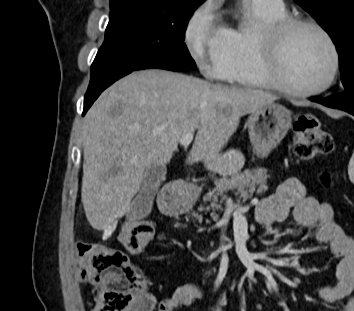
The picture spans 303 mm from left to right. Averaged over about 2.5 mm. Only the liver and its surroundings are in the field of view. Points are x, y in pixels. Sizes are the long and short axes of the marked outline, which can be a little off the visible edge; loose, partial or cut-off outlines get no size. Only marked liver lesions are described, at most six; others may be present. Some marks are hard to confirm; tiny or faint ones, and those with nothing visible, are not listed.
CT of the upper abdomen with intravenous contrast, portal venous phase, coronal reconstruction, abdominal window (level 60, width 360 HU).
FINDINGS: Four focal liver lesions are marked on this plane. (1) 2.3 x 1.2 cm hypoattenuating, poorly enhancing lesion in the right lobe, at (116, 169). (2) 1.7 x 1.1 cm oval poorly enhancing, hypoattenuating lesion in the left hepatic lobe, at (226, 110). (3) Ovoid poorly enhancing, hypoattenuating lesion, 1.6 x 1.2 cm, in the right hepatic lobe, at (115, 110). (4) 0.8 cm hypoattenuating focal lesion in the liver, at (191, 113). Lesion 1 is hypoattenuating to the liver parenchyma by about 35 HU (40 versus 75 HU).
Summary: Multiple liver lesions in both lobes, up to 2.3 cm here. All are hypoattenuating to the liver.